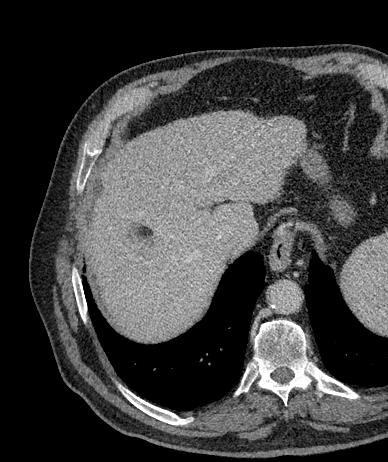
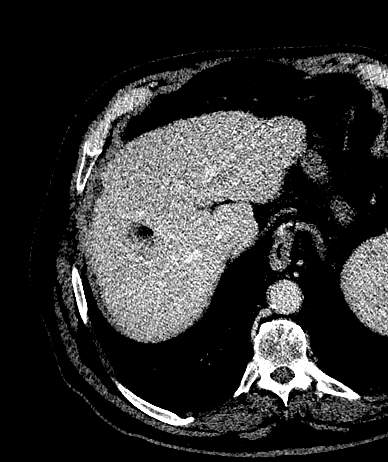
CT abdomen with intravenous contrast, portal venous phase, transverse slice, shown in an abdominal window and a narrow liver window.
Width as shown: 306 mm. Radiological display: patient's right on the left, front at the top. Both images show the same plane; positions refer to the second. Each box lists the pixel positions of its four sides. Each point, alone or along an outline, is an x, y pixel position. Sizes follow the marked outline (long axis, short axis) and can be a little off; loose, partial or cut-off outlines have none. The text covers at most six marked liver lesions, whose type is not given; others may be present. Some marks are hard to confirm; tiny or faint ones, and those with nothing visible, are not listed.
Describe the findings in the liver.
A hypoattenuating lesion is seen in the right liver lobe; it measures about 22 x 18 mm on this slice.
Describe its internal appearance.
It is hypoattenuating to the liver parenchyma by about 50 HU (40 versus 90 HU). Its attenuation is heterogeneous, from about -40 to 85 HU.
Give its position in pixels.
Location on the image: left=127, top=226, right=152, bottom=248.